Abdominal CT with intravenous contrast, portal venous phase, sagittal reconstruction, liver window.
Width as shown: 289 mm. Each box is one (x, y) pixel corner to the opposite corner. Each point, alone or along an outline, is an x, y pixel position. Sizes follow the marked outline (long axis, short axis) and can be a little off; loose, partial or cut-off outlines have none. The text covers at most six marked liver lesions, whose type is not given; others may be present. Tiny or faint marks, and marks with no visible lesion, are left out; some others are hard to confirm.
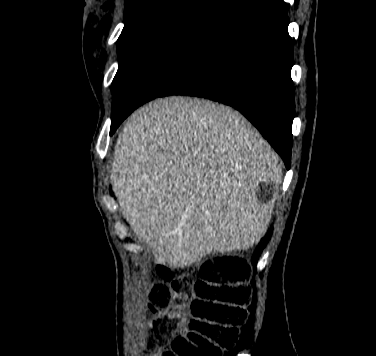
On this image: This plane shows a round hypoattenuating lesion in the right lobe, toward the back, about 1.8 x 1.5 cm. It is hypoattenuating to the liver parenchyma by about 60 HU (40 versus 100 HU). It is well defined. Location on the image: (256, 181) to (275, 202).
Impression: Round hypoattenuating lesion in the right lobe, up to 1.8 cm here.